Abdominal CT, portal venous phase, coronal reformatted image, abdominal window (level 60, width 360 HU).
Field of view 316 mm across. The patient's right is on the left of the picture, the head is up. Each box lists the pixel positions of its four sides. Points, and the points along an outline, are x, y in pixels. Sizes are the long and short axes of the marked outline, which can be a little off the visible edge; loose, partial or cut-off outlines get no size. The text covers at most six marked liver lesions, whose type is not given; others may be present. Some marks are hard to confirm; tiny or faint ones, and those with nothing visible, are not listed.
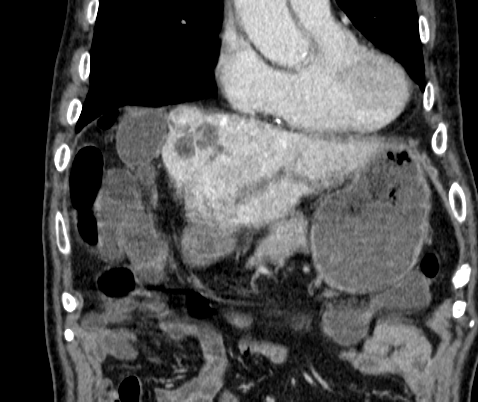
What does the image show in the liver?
A large lesion is seen in the liver.
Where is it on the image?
Location on the image: (237, 158).